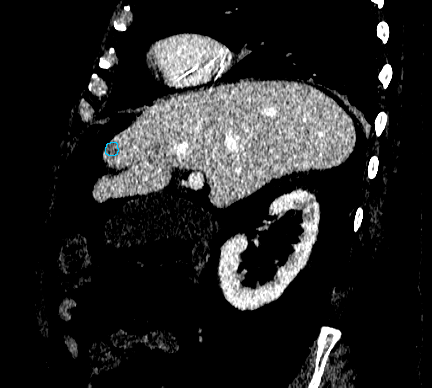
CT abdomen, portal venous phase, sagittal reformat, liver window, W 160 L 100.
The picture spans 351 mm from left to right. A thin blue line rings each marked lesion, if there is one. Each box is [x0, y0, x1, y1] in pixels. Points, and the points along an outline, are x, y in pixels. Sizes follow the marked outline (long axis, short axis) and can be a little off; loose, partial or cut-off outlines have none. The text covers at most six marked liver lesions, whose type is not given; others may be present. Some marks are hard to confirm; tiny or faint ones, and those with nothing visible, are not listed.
Findings: Hypoattenuating lesion in the liver, subcapsular, about 1.1 x 1.0 cm. It is hypoattenuating to the liver parenchyma by about 30 HU (85 versus 115 HU).
Summary: Hypoattenuating lesion, 1.1 cm, in the liver.